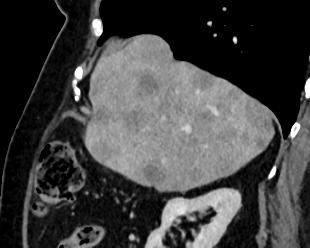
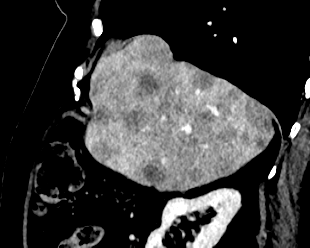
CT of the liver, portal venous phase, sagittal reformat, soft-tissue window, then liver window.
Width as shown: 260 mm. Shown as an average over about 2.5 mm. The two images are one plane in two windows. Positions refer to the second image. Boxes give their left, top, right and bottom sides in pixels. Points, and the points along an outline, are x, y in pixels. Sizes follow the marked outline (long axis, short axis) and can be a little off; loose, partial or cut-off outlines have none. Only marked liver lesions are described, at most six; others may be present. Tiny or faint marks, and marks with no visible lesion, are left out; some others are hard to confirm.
This plane shows at least ten marked areas, which belong to at least six liver lesions. (1a) Large lobulated faintly hypoattenuating part in the liver, subcapsular, at (107, 91). (1b) Slightly hypoattenuating part in the right lobe, posteriorly, at (208, 118). (1c) Lobulated hypoattenuating part in the right hepatic lobe, toward the back, 41 x 21 mm overall, within left=247, top=101, right=272, bottom=148. (2) Hypoattenuating, poorly enhancing lesion, in the right liver lobe, subcapsular, at (153, 173). (3) 27 x 21 mm hypoattenuating, poorly enhancing lesion in the liver, within left=136, top=69, right=160, bottom=99. (1d) Hypoattenuating part, 22 x 18 mm, in the liver, abutting the liver capsule, within left=93, top=142, right=118, bottom=162. Part 1a's attenuation is about 85 HU; the adjacent liver is about 95 HU. It could be a cluster of lesions or two adjacent lesions that have merged.